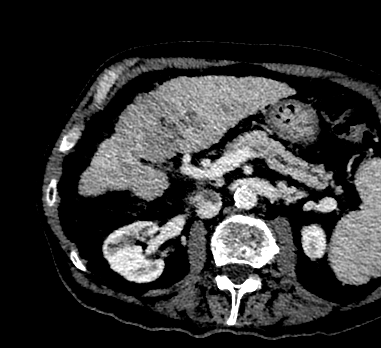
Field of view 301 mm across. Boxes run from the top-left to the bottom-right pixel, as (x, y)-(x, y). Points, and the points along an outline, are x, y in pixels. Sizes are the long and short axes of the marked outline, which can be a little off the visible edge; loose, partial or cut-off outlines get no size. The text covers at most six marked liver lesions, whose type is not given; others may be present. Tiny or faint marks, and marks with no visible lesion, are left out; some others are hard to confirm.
Portal venous CT of the liver, axial image, liver window, W 180 L 80.
- Findings: This slice shows two marked liver lesions. (1) Faintly hypoattenuating mass, 3.2 x 2.8 cm, in the liver, within (143, 122)-(178, 160). (2) Hypoattenuating lesion, in the liver, at (189, 120).
- Appearance: Lesion 1 measures about 80 HU against about 95 HU in the liver around it.
- Impression: Two liver lesions, the largest 3.2 cm on this slice.